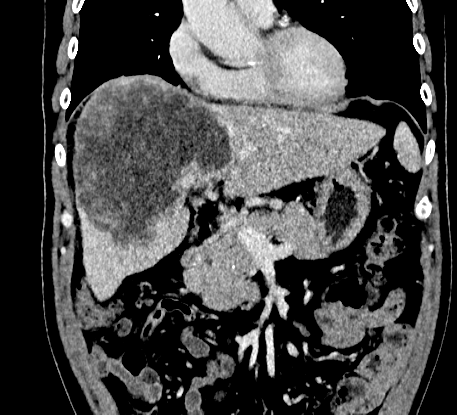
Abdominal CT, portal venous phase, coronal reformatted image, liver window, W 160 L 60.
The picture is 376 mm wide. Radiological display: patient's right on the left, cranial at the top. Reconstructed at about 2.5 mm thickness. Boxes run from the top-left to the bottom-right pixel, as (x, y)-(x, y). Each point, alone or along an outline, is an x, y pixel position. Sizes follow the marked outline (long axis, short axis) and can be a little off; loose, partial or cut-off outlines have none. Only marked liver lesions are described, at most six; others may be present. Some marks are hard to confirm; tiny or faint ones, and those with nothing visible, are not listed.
- Findings: This plane shows a large poorly enhancing, hypoattenuating mass mostly in the right hepatic lobe.
- Appearance: It measures about 35 HU against about 85 HU in the liver around it.
- Position: It lies at (139, 138).
- Impression: Large poorly enhancing, hypoattenuating mass mostly in the right hepatic lobe on this plane.